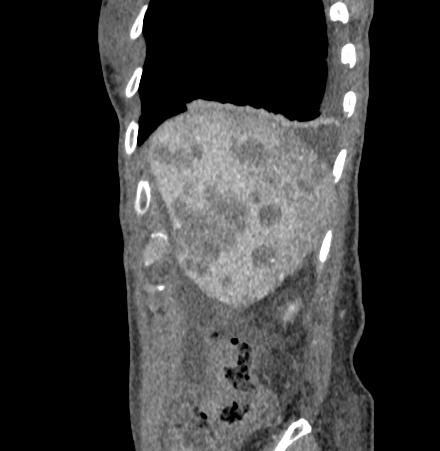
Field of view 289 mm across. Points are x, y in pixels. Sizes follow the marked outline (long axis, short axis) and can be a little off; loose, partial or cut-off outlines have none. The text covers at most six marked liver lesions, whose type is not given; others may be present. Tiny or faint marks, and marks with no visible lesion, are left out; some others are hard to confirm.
Abdominal CT with intravenous contrast, portal venous phase, sagittal reconstruction, soft-tissue window.
{"findings": "There are eight marked areas on this plane; they are parts of four liver lesions. (1a) Large hypoattenuating part in the right liver lobe, at (206, 231). Only its margin lies in this plane. (1b) Hypoattenuating, poorly enhancing part in the right hepatic lobe, at (249, 152). Only its margin lies in this plane. (2) Hypoattenuating mass, 32 by 13 mm overall, in the right hepatic lobe, at (182, 160). (1c) Poorly enhancing, hypoattenuating part, in the right lobe, posteriorly, at (308, 185). Only its margin lies in this plane. (3) 18 by 15 mm hypoattenuating, poorly enhancing lesion in the right lobe, at (265, 256). (4a) 16 by 15 mm round hypoattenuating part in the right hepatic lobe, at (269, 214).", "appearance": "Part 1a's attenuation is about 65 HU; the adjacent liver is about 115 HU. It shows heterogeneous contrast enhancement, from about 40 to 95 HU. Its outline is notched, as when neighboring lesions touch.", "impression": "Multiple liver lesions in the right lobe. All are hypoattenuating to the liver."}